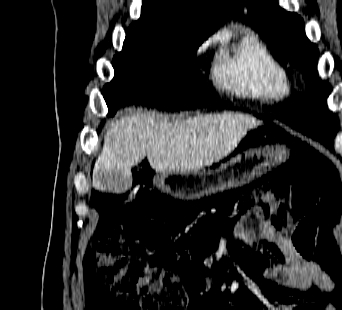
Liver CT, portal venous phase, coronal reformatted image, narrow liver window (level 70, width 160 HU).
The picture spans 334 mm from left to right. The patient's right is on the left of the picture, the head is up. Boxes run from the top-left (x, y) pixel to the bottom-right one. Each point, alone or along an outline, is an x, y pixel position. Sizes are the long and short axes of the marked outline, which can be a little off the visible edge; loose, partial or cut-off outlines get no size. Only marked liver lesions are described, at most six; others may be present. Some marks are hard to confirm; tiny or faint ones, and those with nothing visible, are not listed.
This plane shows an oval hypoattenuating lesion in the right liver lobe, subcapsular, about 35 x 21 mm. It is hypoattenuating to the liver parenchyma by about 25 HU (70 versus 95 HU). Its edge follows 99,169 118,169 118,171 122,172 123,175 130,175 129,189 99,189 98,184 96,183 95,180.